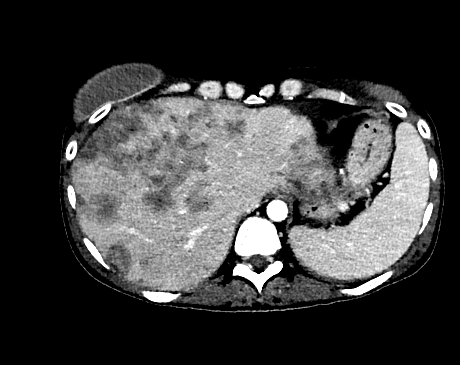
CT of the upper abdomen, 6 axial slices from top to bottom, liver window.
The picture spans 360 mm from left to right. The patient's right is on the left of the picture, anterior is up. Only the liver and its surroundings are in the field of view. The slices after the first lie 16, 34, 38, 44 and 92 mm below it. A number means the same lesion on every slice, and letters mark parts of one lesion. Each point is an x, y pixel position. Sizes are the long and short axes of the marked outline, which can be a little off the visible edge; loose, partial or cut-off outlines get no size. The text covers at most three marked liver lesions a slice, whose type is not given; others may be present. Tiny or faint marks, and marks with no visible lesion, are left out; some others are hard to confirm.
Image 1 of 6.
There are at least six marked areas on this slice; they are parts of at least four liver lesions. (1a) Large hypoattenuating part, mainly in the right lobe, at (165, 154). (1b) 25 by 25 mm rounded hypoattenuating part in the right liver lobe, at (104, 208). (2) 28 by 21 mm hypoattenuating lesion mainly in the right lobe, at (199, 199). Part 1a measures about 75 HU against about 105 HU in the liver around it. It may consist of adjoining lesions.
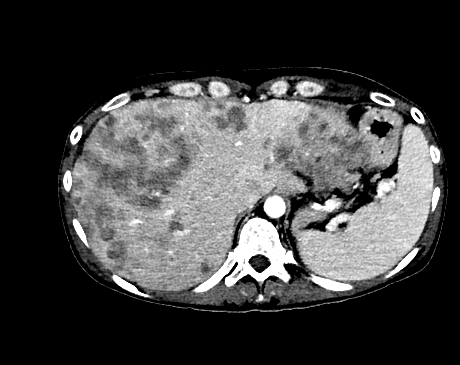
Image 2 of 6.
At least five marked liver lesions are seen on this slice. (1) Hypoattenuating lesion mainly in the right lobe, 128 by 80 mm overall, at (144, 166). (3) Hypoattenuating mass lesion, 67 by 58 mm, mostly in the left hepatic lobe, at (325, 154). (4) Hypoattenuating mass, 30 by 24 mm, mostly in the left hepatic lobe, at (233, 119). Lesion 1 is hypoattenuating to the liver parenchyma by about 25 HU (80 versus 105 HU). Its outline is notched, as when neighboring lesions touch.
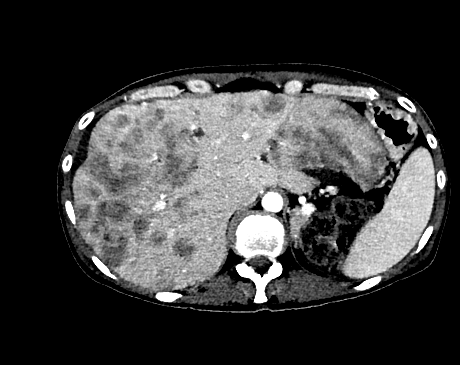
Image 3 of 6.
This slice shows at least six marked areas, which belong to at least five liver lesions. (1a) Large hypoattenuating part mainly in the right lobe, at (130, 160). (3) Large hypoattenuating mass lesion, mostly in the left hepatic lobe, at (317, 146). (5) Hypoattenuating lesion, 18 by 16 mm, in the right liver lobe, toward the back, at (183, 247). Part 1a's attenuation is about 85 HU; the adjacent liver is about 105 HU. It is heterogeneous, ranging from about 55 to 110 HU.
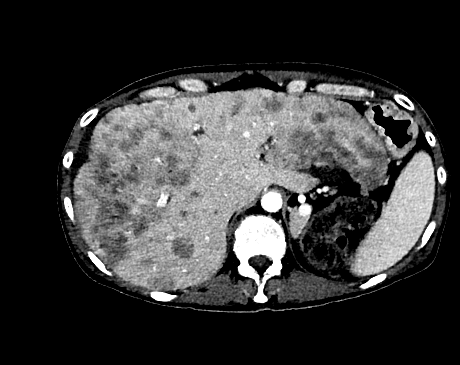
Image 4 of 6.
This slice shows at least nine marked areas, which belong to at least eight liver lesions. (1a) Lobulated hypoattenuating part mainly in the right lobe, 127 by 83 mm overall, at (129, 159). (3) Hypoattenuating mass lesion mainly in the left lobe, 92 by 48 mm overall, at (317, 146). (5) Hypoattenuating focal lesion, 19 by 17 mm, in the right hepatic lobe, posteriorly, at (183, 247). Part 1a measures about 80 HU against about 105 HU in the liver around it. It may consist of adjoining lesions.
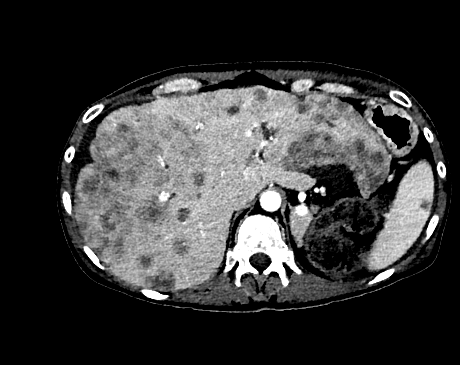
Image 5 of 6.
This slice shows at least 12 marked areas, which belong to at least nine liver lesions. (1a) Large faintly hypoattenuating part mainly in the right lobe, at (129, 154). (3a) Large hypoattenuating part mainly in the left lobe, at (314, 147). (6) 23 by 16 mm hypoattenuating lesion in the right lobe, toward the back, at (159, 281). Part 1a measures about 85 HU against about 100 HU in the liver around it. It may consist of adjoining lesions.
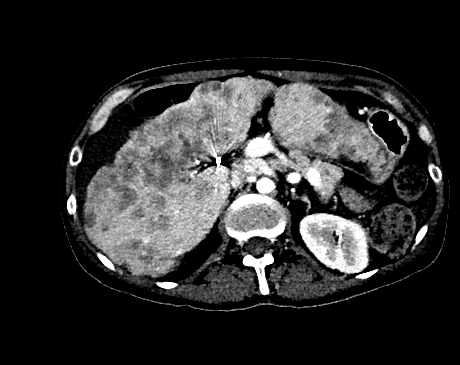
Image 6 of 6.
Six focal liver lesions are marked on this slice. (1) Large hypoattenuating lesion, mainly in the right lobe, at (158, 158). (3) Hypoattenuating mass lesion mostly in the left hepatic lobe, at (340, 132). It is larger on the slices above. (7) Hypoattenuating lesion mostly in the left hepatic lobe, at (225, 91). Lesion 1 measures about 80 HU against about 110 HU in the liver around it. Its outline is notched, as when neighboring lesions touch.
IMPRESSION: The scan holds more than 15 marked liver lesions in both lobes.